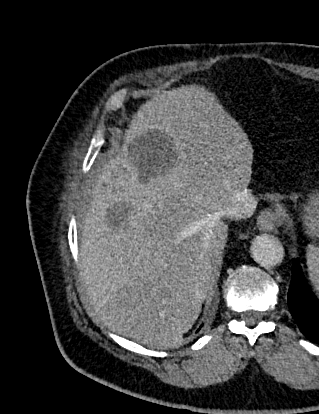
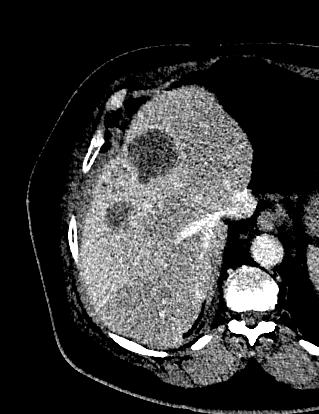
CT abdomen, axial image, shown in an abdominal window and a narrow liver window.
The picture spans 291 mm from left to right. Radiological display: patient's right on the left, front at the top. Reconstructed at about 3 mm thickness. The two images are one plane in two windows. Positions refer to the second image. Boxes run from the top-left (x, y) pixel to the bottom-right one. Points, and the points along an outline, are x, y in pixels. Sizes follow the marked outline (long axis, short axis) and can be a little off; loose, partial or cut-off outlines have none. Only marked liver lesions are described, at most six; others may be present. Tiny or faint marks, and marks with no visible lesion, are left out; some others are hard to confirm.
Description: This slice shows three marked areas that join into one lesion outside it. (1a) 50 x 47 mm hypoattenuating part mainly in the right lobe, within (127, 130) to (177, 182). (1b) Rounded hypoattenuating part, 29 x 25 mm, in the right hepatic lobe, within (104, 201) to (132, 230). (1c) Mildly hypoattenuating part, in the right liver lobe, at (119, 173). Part 1a is hypoattenuating to the liver parenchyma by about 55 HU (25 versus 80 HU).